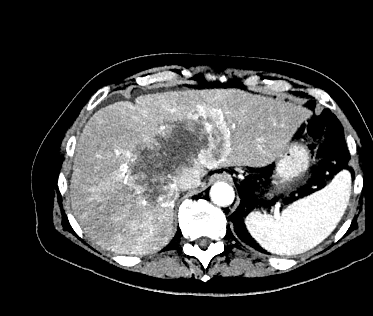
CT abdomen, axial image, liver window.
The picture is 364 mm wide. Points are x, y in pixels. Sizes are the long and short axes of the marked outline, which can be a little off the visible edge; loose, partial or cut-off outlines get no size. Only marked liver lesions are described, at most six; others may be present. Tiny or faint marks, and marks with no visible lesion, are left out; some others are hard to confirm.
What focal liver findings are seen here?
There is a large hypoattenuating lesion in the liver.
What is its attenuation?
It is hypoattenuating to the liver parenchyma by about 40 HU (45 versus 85 HU). It is heterogeneous, ranging from about 25 to 95 HU. Its outline is notched, as when neighboring lesions touch.
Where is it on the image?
Position: (180, 143).